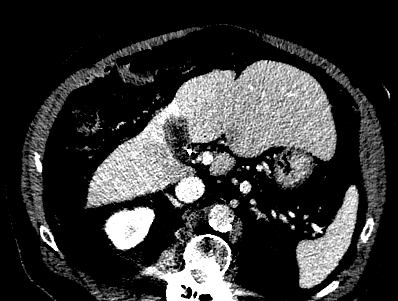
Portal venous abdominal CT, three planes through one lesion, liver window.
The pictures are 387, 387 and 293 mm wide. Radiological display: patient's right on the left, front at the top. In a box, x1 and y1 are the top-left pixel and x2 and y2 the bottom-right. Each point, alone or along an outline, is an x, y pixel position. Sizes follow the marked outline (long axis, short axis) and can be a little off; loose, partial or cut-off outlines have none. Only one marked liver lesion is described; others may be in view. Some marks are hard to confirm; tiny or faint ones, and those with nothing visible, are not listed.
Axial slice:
There is a hypoattenuating lesion in the left hepatic lobe. It measures about 70 HU against about 100 HU in the liver around it. Position: (232, 133).
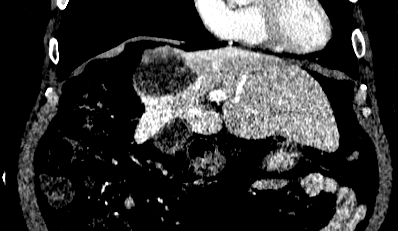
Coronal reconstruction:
Position: (233, 125).
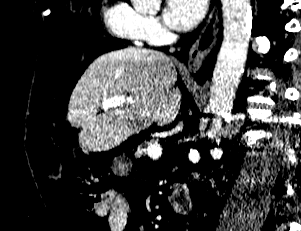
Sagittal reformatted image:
Location on the image: (134, 123).
Conclusion: Hypoattenuating lesion in the left hepatic lobe.